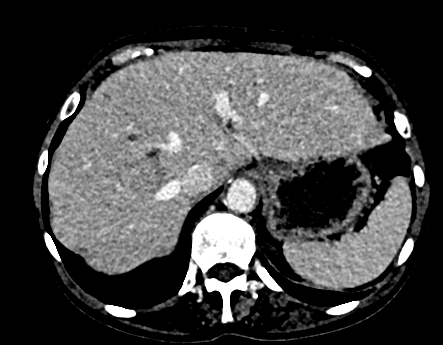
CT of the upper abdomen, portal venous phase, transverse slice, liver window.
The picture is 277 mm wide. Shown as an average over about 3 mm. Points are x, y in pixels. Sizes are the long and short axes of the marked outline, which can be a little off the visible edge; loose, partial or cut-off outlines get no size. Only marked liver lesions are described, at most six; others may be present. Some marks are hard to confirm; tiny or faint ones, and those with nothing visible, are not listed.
- Findings: Hypoattenuating lesion in the liver. This slice passes near its upper end.
- Position: (153, 155).
- Impression: Hypoattenuating lesion in the liver.